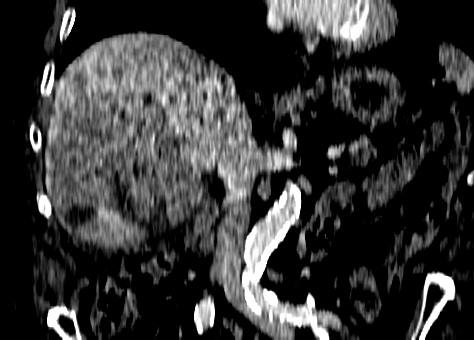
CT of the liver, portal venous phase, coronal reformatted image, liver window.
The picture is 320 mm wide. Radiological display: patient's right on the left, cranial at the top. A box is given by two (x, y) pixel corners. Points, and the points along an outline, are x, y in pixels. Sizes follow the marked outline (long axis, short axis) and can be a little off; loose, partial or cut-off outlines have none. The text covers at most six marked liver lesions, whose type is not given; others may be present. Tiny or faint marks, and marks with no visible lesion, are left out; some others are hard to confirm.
Description: A large hypoattenuating lesion is seen in the right hepatic lobe. Its attenuation is about 85 HU; the adjacent liver is about 120 HU. It is partially enhancing, ranging from about 35 to 115 HU. Location on the image: (122, 181).
Summary: Large hypoattenuating lesion in the right hepatic lobe on this plane.